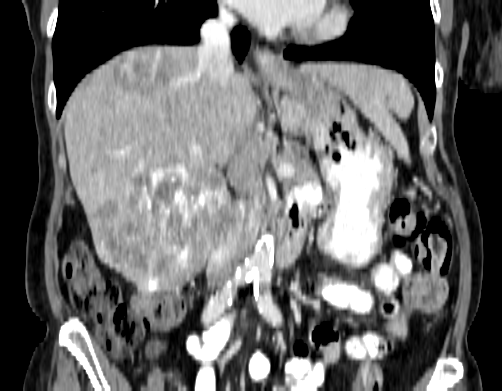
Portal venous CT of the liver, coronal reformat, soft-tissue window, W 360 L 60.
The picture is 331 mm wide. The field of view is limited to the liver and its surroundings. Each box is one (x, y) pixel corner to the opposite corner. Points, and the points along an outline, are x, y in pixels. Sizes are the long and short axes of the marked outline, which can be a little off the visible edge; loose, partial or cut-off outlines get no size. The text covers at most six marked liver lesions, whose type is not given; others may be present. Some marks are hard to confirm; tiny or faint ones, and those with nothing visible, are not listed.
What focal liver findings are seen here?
This plane shows two marked liver lesions. (1) Lesion with heterogeneous enhancement, 94 by 74 mm, mostly in the right hepatic lobe, within (96, 155) to (234, 290). (2) 40 by 32 mm hypoattenuating lesion in the liver, subcapsular, within (113, 45) to (173, 94).
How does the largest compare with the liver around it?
Lesion 1 ranges from about 75 to 195 HU.